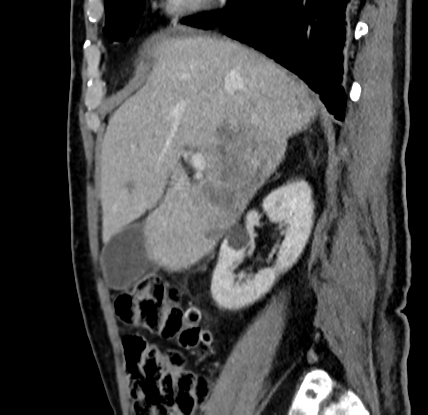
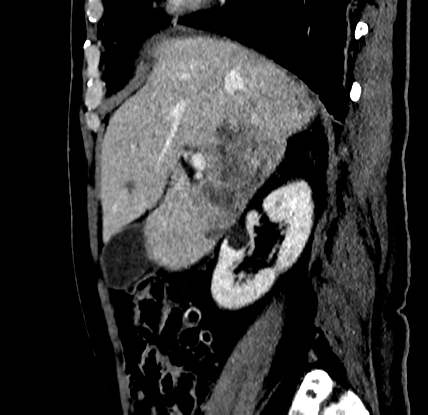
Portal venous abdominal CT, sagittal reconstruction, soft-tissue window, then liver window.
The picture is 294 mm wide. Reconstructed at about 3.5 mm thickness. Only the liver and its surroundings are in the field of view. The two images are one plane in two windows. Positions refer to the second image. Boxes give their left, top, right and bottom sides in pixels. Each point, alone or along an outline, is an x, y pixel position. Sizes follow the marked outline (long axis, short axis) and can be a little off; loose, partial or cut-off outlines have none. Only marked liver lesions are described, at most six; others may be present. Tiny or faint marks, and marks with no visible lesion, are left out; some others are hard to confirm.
Findings: This plane shows at least two marked liver lesions. (1) Large hypoattenuating mass mainly in the right lobe, subcapsular, at (238, 160). (2) Hypoattenuating lesion, 8 mm, in the liver, within left=125, top=180, right=134, bottom=190. Lesion 2 is too small to characterize. Lesion 1 is hypoattenuating to the liver parenchyma by about 30 HU (60 versus 90 HU). It is partially enhancing, ranging from about 35 to 90 HU.
Impression: Multiple liver lesions.